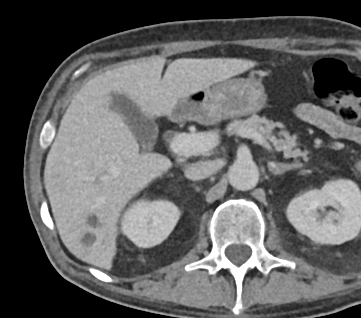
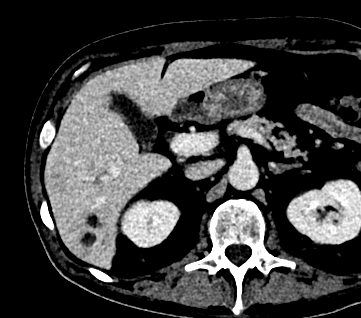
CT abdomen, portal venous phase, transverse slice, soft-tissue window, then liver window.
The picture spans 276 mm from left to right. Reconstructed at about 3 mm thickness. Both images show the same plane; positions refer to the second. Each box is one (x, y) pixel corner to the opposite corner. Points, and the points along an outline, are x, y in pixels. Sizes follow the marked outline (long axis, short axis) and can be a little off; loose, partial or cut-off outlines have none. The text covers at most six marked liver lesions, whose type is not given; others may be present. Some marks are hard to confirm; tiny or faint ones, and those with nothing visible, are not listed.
Findings: This slice shows two marked liver lesions. (1) Hypoattenuating lesion, 12 x 10 mm, in the right lobe, posteriorly, within (81, 232) to (96, 246). (2) Hypoattenuating lesion, 12 x 10 mm, in the right liver lobe, toward the back, within (87, 214) to (100, 227). Lesion 1 is hypoattenuating to the liver parenchyma by about 75 HU (25 versus 100 HU). It is well circumscribed.
Conclusion: Multiple liver lesions in the right lobe, up to 1.2 cm here.